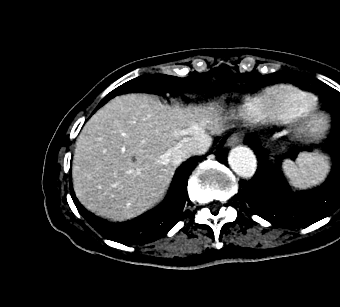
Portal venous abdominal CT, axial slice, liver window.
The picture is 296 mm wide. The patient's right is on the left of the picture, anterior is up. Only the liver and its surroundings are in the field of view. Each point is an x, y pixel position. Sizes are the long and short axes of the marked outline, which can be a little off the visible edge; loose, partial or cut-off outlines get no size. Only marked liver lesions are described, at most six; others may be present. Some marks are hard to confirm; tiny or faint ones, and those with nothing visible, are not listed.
This slice shows a hypoattenuating focal lesion in the right hepatic lobe, about 4 mm. At this size it is too small to characterize. Location on the image: (133, 158).